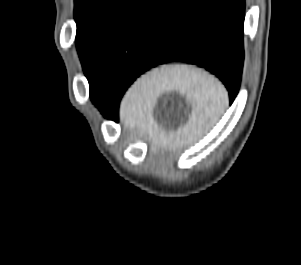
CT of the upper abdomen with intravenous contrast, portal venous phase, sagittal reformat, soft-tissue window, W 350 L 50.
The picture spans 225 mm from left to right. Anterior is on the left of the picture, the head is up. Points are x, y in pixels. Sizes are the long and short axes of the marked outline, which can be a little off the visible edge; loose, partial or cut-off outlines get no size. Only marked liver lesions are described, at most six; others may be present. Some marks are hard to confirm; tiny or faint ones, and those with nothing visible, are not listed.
{"findings": "There is a hypoattenuating lesion in the right hepatic lobe, measuring about 32 by 26 mm.", "appearance": "Its attenuation is about 15 HU; the adjacent liver is about 115 HU. Its margin is well defined.", "impression": "Hypoattenuating lesion, 3.2 cm, in the right hepatic lobe."}